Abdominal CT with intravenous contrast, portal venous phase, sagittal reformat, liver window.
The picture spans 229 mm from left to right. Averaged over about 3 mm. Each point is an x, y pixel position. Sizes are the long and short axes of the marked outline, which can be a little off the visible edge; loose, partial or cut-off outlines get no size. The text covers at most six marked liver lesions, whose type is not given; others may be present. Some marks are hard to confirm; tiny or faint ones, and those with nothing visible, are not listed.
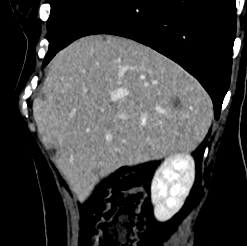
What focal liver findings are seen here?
This plane shows at least three marked liver lesions. (1) 12 x 10 mm round hypoattenuating lesion in the right liver lobe, posteriorly, at (176, 102). (2) Poorly enhancing, hypoattenuating lesion, 10 x 10 mm, in the right hepatic lobe, toward the front, at (51, 152). (3) Hypoattenuating focal lesion, 8 mm, in the liver, at (42, 95). Lesion 3 is too small to characterize.
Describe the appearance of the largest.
Lesion 1 measures about 70 HU against about 115 HU in the liver around it.